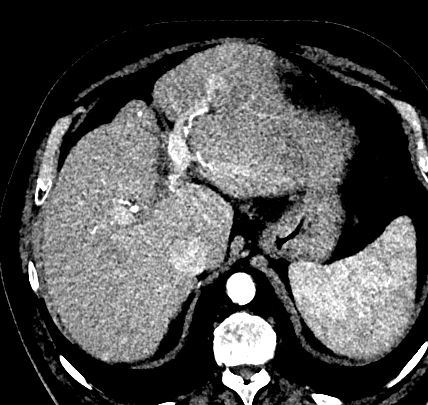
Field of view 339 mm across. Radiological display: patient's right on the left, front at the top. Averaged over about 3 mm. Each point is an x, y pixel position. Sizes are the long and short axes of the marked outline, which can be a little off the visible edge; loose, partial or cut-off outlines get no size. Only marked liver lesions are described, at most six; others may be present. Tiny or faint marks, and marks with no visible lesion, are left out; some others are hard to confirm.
CT of the upper abdomen, axial image, liver window, W 160 L 60.
- Findings: A hyperattenuating lesion is seen in the left hepatic lobe.
- Appearance: It is hyperattenuating to the liver parenchyma by about 25 HU (95 versus 70 HU).
- Position: (216, 85).
- Impression: Hyperattenuating lesion in the left hepatic lobe.